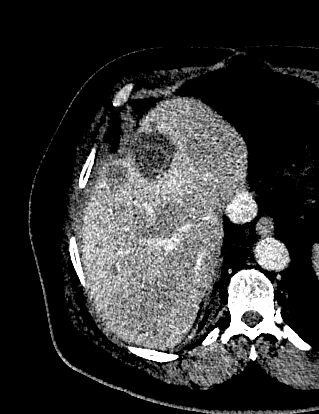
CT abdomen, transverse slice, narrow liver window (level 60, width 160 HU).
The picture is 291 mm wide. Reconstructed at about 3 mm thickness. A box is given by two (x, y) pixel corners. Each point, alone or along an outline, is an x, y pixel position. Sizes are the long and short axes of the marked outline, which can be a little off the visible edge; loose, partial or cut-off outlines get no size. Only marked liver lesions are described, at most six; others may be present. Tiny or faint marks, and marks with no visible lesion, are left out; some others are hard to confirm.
On this image: One marked liver lesion appears as at least two separate parts on this slice. (1a) 47 by 44 mm hypoattenuating part in the liver, within (127, 130)-(176, 180). (1b) Hypoattenuating part, 24 by 22 mm, in the right lobe, within (105, 164)-(128, 187). Part 1a's attenuation is about 25 HU; the adjacent liver is about 80 HU.